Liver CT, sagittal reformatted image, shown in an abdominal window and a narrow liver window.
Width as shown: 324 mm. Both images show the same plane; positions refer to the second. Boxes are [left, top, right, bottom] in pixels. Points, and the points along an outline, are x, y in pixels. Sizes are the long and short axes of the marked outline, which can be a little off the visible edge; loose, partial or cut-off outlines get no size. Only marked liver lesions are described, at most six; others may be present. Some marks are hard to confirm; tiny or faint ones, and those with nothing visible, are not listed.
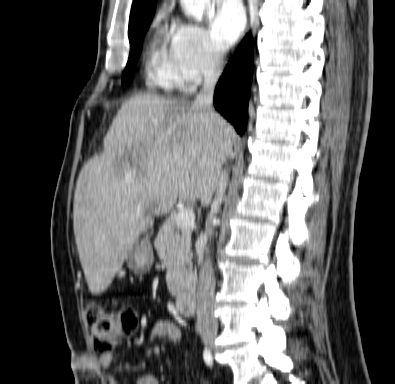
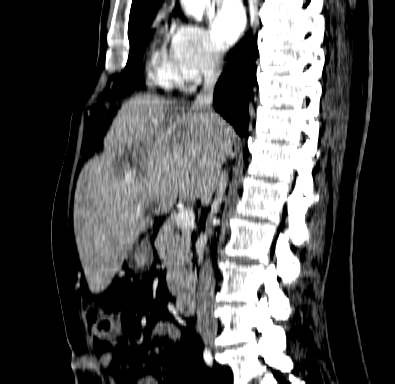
- Findings: This plane shows three marked areas, which belong to two liver lesions. (1a) Hypoattenuating part, in the left liver lobe, at (133, 158). This plane passes near its edge. (1b) Hypoattenuating part, mostly in the left hepatic lobe, at (172, 123). This plane passes near its edge. (2) Hypoattenuating lesion, in the left liver lobe, at (151, 208).
- Appearance: Part 1a is hypoattenuating to the liver parenchyma by about 30 HU (75 versus 105 HU).
- Impression: Multiple liver lesions in the left lobe. All are hypoattenuating to the liver.